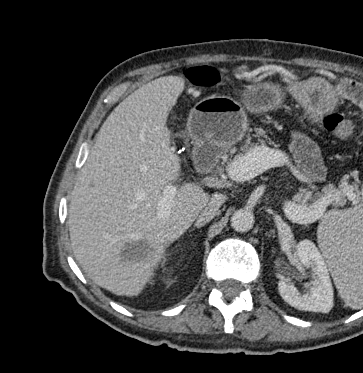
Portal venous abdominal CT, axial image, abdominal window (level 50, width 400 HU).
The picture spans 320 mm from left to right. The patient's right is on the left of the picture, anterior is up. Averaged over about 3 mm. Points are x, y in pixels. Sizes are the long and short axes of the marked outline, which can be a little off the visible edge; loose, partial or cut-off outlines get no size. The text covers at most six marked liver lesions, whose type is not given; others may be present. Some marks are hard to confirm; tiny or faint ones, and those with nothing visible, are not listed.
Description: An ovoid poorly enhancing, hypoattenuating focal lesion is seen in the right liver lobe, posteriorly; it measures about 28 x 19 mm on this slice. Its attenuation is about 40 HU; the adjacent liver is about 95 HU.
Conclusion: Ovoid poorly enhancing, hypoattenuating focal lesion in the right liver lobe, up to 2.8 cm here.